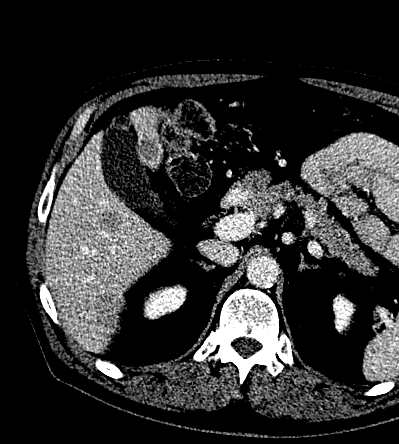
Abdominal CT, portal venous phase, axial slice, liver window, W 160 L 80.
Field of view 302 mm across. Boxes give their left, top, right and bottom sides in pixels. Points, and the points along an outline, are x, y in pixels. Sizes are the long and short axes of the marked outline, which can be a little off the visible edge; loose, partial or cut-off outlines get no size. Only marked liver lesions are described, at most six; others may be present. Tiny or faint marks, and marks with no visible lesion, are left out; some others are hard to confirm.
This slice shows three marked liver lesions. (1) Faintly hypoattenuating lesion, in the right liver lobe, at (107, 307). (2) Hypoattenuating lesion, 1.8 x 1.5 cm, in the right hepatic lobe, outline (104, 212) (114, 212) (120, 217) (121, 223) (117, 229) (109, 231) (101, 227) (99, 218). (3) Hypoattenuating lesion, 1.8 x 1.4 cm, in the liver, outline (143, 139) (153, 141) (158, 148) (158, 153) (156, 157) (152, 160) (148, 161) (144, 159) (141, 155) (140, 142). Lesion 1 is hypoattenuating to the liver parenchyma by about 15 HU (75 versus 90 HU).